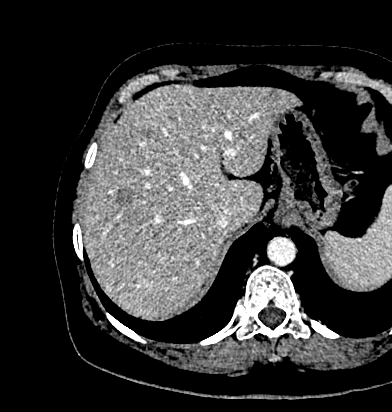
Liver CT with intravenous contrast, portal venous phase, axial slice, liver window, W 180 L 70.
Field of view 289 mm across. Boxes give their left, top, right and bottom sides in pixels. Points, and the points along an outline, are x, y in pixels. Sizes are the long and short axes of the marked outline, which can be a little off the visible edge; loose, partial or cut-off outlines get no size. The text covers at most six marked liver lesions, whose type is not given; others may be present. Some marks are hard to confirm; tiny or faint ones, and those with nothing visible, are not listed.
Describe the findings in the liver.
Two marked liver lesions are seen on this slice. (1) Rounded hypoattenuating lesion, 13 x 13 mm, in the right hepatic lobe, within left=116, top=188, right=132, bottom=204. (2) Hypoattenuating lesion, in the right liver lobe, toward the front, at (147, 134).
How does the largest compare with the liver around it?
Lesion 1's attenuation is about 65 HU; the adjacent liver is about 85 HU.